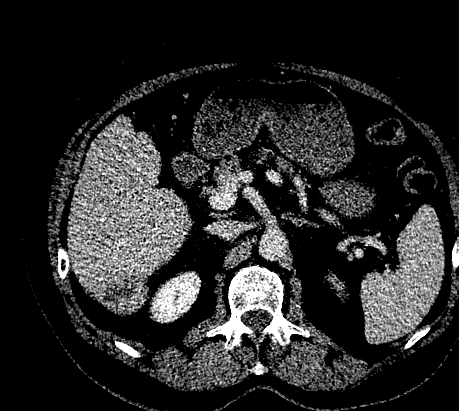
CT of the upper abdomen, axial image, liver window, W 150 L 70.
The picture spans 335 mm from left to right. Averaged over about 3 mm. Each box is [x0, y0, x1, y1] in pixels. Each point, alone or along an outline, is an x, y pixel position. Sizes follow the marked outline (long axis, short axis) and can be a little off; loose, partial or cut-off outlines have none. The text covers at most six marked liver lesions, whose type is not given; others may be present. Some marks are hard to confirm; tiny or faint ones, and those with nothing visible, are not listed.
FINDINGS: A hypoattenuating focal lesion is seen in the right liver lobe, toward the back. This slice passes near its lower end. Its attenuation is about 35 HU; the adjacent liver is about 70 HU. It lies at (113, 295).
Conclusion: Hypoattenuating focal lesion in the right liver lobe on this slice.